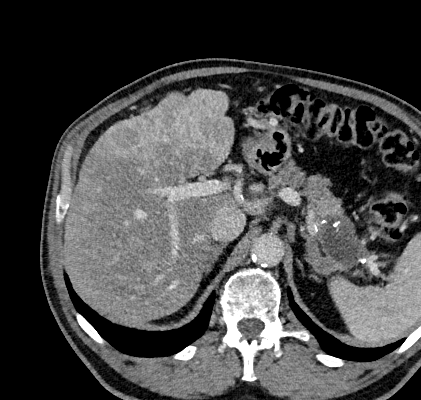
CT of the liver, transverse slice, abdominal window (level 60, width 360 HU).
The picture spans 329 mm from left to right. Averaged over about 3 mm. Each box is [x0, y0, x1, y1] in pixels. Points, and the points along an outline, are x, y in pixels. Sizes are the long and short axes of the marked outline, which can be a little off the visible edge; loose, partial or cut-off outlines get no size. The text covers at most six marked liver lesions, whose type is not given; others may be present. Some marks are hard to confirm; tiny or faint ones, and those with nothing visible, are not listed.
One marked liver lesion appears as three separate parts on this slice. (1a) Large part mainly in the right lobe, at (105, 166). (1b) Part in the liver, abutting the liver capsule, at (175, 101). (1c) Part in the left lobe, at (215, 130).